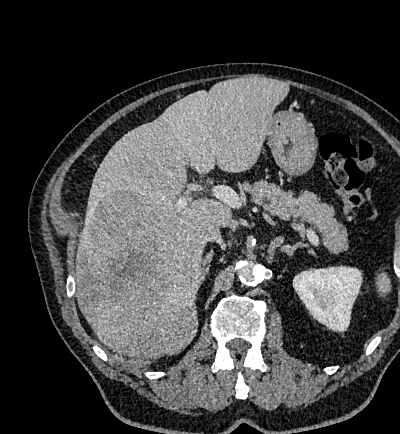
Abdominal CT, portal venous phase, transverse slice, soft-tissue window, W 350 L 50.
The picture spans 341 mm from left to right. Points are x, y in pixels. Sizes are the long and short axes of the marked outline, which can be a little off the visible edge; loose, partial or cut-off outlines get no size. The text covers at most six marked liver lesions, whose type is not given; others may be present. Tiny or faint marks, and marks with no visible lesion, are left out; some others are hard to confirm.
This slice shows two marked areas that join into one lesion outside it. (1a) Large hypoattenuating part, mostly in the right hepatic lobe, at (138, 305). (1b) Hypoattenuating part, in the right lobe, at (185, 269). Part 1a's attenuation is about 75 HU; the adjacent liver is about 95 HU.